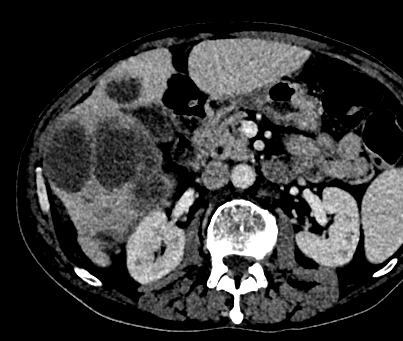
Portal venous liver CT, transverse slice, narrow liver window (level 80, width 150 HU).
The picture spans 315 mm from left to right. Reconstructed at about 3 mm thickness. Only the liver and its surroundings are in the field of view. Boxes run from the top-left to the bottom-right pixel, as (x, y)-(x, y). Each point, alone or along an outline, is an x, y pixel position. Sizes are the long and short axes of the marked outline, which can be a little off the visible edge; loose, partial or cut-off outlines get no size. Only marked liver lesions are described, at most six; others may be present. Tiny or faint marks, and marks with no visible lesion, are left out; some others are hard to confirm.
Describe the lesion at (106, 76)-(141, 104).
Hypoattenuating lesion mostly in the right hepatic lobe, about 2.9 x 2.3 cm. It is hypoattenuating to the liver parenchyma by about 55 HU (30 versus 85 HU). Its margin is well defined.
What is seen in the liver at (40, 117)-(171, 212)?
Lobulated poorly enhancing, hypoattenuating mass lesion mostly in the right hepatic lobe, about 10.8 x 6.3 cm overall. Its attenuation is about 35 HU; the adjacent liver is about 80 HU. Its outline is notched, as when neighboring lesions touch.